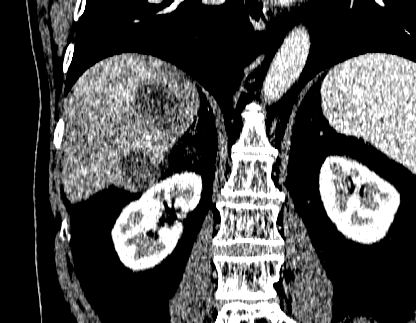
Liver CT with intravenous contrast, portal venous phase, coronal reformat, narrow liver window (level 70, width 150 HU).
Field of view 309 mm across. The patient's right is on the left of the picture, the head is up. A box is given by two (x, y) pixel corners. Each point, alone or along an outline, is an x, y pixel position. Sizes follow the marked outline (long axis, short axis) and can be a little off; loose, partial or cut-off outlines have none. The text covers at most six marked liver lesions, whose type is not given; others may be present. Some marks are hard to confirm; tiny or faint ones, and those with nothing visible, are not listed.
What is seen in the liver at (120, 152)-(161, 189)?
Rounded hypoattenuating, poorly enhancing lesion in the right hepatic lobe, about 3.1 x 2.8 cm. It measures about 40 HU against about 90 HU in the liver around it.
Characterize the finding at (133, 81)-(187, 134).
Oval poorly enhancing, hypoattenuating lesion in the right lobe, about 4.6 x 3.1 cm. Its attenuation is about 45 HU; the adjacent liver is about 80 HU.